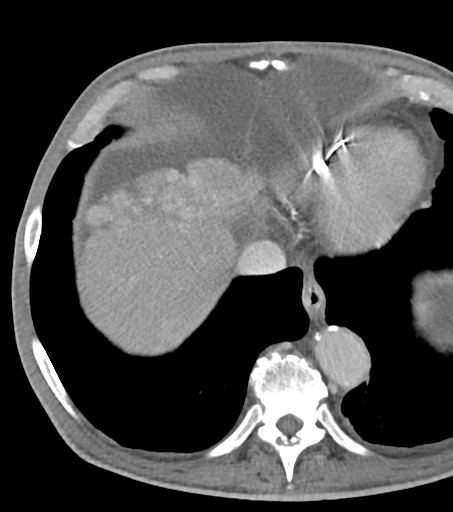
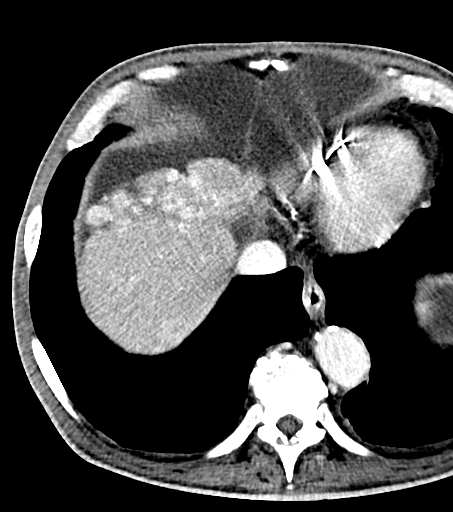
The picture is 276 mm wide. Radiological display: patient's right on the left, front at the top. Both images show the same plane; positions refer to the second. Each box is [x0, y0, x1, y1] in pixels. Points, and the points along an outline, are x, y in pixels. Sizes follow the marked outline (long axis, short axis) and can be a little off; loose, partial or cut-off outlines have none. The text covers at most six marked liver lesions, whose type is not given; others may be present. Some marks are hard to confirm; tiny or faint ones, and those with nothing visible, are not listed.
Portal venous CT of the liver, axial image, shown in an abdominal window and a narrow liver window.
This slice shows at least four marked areas that join into one lesion outside it. (1a) Hypoattenuating part in the liver, at (158, 190). This slice passes near its upper end. (1b) Hyperattenuating part, in the liver, at (173, 204). It is larger on the slices below. (1c) Rounded hyperattenuating part, in the right lobe, at (97, 215). It is larger on the slices below. (1d) Hyperattenuating part in the liver, at (174, 179). This slice passes near its upper end. Part 1a's attenuation is about 55 HU; the adjacent liver is about 75 HU. It may consist of adjoining lesions.